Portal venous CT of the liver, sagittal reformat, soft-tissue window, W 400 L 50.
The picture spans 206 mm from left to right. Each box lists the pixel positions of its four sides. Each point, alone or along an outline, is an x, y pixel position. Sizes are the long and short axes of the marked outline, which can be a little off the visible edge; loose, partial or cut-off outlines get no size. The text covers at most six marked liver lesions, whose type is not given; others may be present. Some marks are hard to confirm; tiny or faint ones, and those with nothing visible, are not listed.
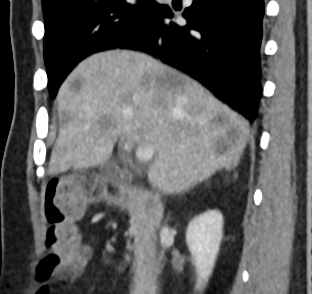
On this image: Five focal liver lesions are marked on this plane. (1) Lobulated hypoattenuating mass in the liver, subcapsular, at (228, 145). (2) Lobulated hypoattenuating, poorly enhancing mass in the liver, subcapsular, 32 by 26 mm overall, within left=140, top=68, right=188, bottom=107. (3) 17 by 13 mm hypoattenuating, poorly enhancing lesion in the liver, within left=97, top=114, right=117, bottom=135. (4) Rounded hypoattenuating lesion, 12 by 11 mm, in the liver, abutting the liver capsule, within left=67, top=76, right=83, bottom=91. (5) 10 by 10 mm rounded poorly enhancing, hypoattenuating lesion in the liver, within left=57, top=111, right=71, bottom=125. Lesion 1's attenuation is about 60 HU; the adjacent liver is about 100 HU. It is partially enhancing, ranging from about 30 to 95 HU. It could be a cluster of lesions or two adjacent lesions that have merged.
Summary: Multiple liver lesions. All are hypoattenuating to the liver.